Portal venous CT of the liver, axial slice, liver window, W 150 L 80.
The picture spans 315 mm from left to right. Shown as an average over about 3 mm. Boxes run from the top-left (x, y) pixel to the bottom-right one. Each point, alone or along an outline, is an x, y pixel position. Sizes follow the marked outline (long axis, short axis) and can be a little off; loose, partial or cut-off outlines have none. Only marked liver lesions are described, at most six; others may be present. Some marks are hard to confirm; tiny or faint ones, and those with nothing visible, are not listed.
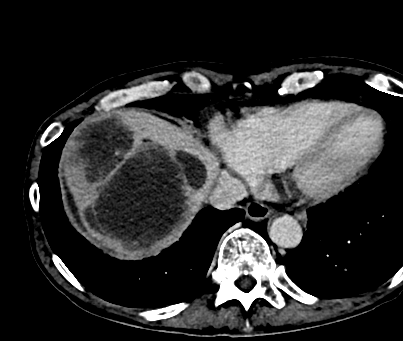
FINDINGS: There is a lobulated hypoattenuating lesion mostly in the right hepatic lobe, measuring about 111 by 90 mm overall. It measures about 30 HU against about 80 HU in the liver around it. It could be a cluster of lesions or two adjacent lesions that have merged. It lies within (69, 117) to (205, 250).
Summary: Lobulated hypoattenuating lesion, 11.1 cm, mostly in the right hepatic lobe.